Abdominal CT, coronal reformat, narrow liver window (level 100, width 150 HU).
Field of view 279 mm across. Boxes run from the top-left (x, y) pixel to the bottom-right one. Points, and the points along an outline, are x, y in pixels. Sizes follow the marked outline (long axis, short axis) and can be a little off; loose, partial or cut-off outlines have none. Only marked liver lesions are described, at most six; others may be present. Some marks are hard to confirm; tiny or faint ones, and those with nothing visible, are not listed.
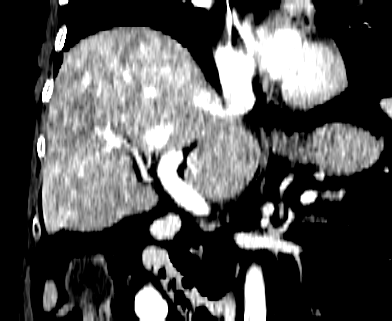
Findings: This plane shows a hypoattenuating lesion in the right hepatic lobe. Its attenuation is about 105 HU; the adjacent liver is about 125 HU. Position: (82, 104).
IMPRESSION: Hypoattenuating lesion in the right hepatic lobe.